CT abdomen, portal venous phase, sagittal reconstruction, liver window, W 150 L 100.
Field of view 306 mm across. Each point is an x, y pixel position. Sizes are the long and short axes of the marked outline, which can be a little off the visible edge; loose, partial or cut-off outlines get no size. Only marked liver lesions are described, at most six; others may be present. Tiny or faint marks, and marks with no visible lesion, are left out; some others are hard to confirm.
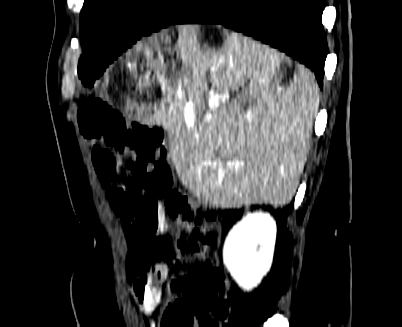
On this image: At least three marked liver lesions are seen on this plane. (1) 75 by 48 mm hypoattenuating lesion in the right hepatic lobe, subcapsular, at (137, 81). (2) 24 by 21 mm rounded hypoattenuating, poorly enhancing lesion in the right liver lobe, subcapsular, at (208, 36). (3) Hypoattenuating focal lesion, 22 by 15 mm, in the right hepatic lobe, toward the back, at (285, 72). Lesion 1's attenuation is about 80 HU; the adjacent liver is about 120 HU. It is partially enhancing, ranging from about 35 to 120 HU.
Conclusion: Multiple liver lesions in the right lobe, up to 7.5 cm here. All are hypoattenuating to the liver.